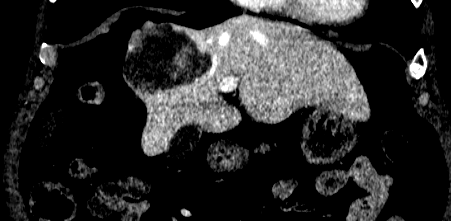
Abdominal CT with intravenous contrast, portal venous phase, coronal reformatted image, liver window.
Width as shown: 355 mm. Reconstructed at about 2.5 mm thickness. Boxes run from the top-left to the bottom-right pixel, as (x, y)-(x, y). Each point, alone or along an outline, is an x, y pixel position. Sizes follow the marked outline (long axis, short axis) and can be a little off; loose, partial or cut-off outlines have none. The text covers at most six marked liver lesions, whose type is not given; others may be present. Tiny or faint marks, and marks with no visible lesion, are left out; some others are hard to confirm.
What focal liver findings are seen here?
Ovoid hypoattenuating lesion in the liver, subcapsular, about 70 by 51 mm.
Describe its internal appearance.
It is hypoattenuating to the liver parenchyma by about 95 HU (40 versus 135 HU). It enhances only in part.
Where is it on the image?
Its edge follows (163, 24) (171, 25) (174, 29) (180, 30) (195, 44) (201, 53) (208, 53) (211, 65) (205, 73) (197, 76) (190, 83) (156, 90) (152, 93) (144, 93) (128, 82) (124, 74) (124, 64) (128, 53) (134, 45) (134, 39) (138, 34) (150, 27) (156, 27) (157, 25).